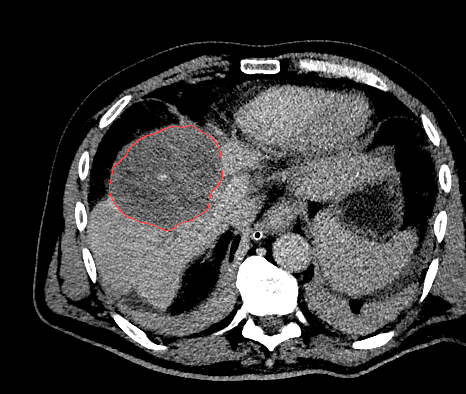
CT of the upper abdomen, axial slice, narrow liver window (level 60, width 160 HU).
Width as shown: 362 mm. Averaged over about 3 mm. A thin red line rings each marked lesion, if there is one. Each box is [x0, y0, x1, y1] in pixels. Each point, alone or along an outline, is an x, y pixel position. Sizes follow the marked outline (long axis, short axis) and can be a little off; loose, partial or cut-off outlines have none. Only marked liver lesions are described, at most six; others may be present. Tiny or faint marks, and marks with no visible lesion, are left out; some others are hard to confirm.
There is a hypoattenuating lesion mainly in the right lobe, measuring about 91 x 74 mm. It measures about 45 HU against about 65 HU in the liver around it.